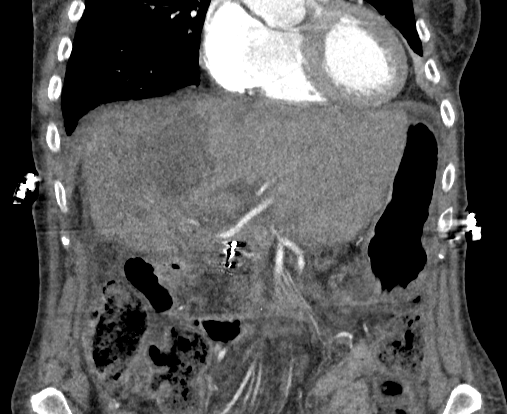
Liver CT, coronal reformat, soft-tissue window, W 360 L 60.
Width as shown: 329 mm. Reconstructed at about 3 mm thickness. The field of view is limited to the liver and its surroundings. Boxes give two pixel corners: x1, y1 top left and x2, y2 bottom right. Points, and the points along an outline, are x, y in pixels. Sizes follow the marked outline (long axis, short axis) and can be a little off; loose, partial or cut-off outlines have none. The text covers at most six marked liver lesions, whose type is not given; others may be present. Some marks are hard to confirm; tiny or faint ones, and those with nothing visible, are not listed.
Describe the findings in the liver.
Large lobulated mass in the liver.
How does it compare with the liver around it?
It may consist of adjoining lesions.
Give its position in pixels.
Location on the image: (165, 164).